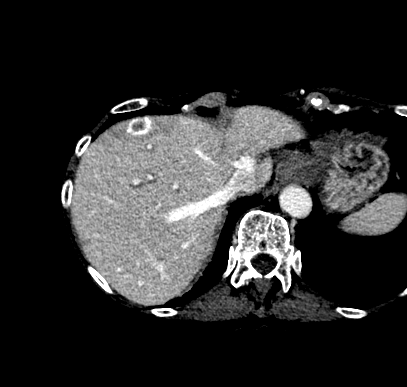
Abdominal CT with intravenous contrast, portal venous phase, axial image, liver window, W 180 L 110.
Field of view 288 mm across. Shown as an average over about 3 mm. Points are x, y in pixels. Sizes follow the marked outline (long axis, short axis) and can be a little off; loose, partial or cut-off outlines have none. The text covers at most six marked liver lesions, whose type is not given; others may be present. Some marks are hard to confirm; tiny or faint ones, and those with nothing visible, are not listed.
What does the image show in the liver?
There is an ovoid hyperattenuating lesion in the right lobe, toward the front, measuring about 21 x 14 mm.
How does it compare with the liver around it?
It is hyperattenuating to the liver parenchyma by about 30 HU (155 versus 125 HU).